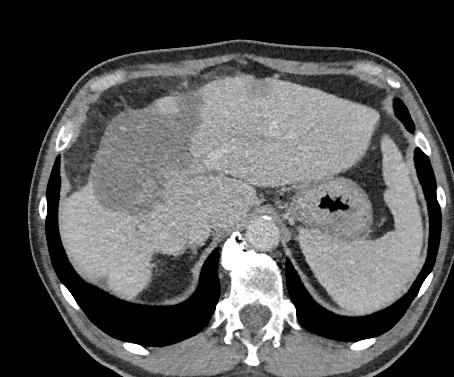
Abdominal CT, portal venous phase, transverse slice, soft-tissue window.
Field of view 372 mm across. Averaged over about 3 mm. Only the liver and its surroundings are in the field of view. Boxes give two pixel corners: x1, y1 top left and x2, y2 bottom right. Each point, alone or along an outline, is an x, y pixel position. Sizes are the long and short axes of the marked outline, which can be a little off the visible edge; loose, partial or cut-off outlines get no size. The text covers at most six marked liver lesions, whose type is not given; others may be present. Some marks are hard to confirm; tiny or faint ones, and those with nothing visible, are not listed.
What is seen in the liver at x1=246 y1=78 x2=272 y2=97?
Oval hypoattenuating lesion in the left lobe, subcapsular, about 22 by 16 mm. It is hypoattenuating to the liver parenchyma by about 35 HU (70 versus 105 HU).
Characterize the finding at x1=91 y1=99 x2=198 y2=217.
Hypoattenuating, poorly enhancing mass lesion mainly in the right lobe, subcapsular, about 116 by 69 mm. It is hypoattenuating to the liver parenchyma by about 50 HU (45 versus 95 HU).